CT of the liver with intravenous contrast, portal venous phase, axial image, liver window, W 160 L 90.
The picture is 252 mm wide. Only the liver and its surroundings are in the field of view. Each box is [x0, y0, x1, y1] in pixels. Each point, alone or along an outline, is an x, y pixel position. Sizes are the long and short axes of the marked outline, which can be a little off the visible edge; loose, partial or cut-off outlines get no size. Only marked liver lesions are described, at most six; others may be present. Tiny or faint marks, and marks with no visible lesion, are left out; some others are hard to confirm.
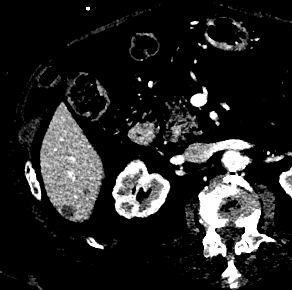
Two focal liver lesions are marked on this slice. (1) 13 by 11 mm rounded hypoattenuating, poorly enhancing lesion in the right lobe, toward the back, subcapsular, outline 63,206 72,207 75,210 74,215 69,218 64,217 61,213 61,209. (2) Hypoattenuating lesion, 5 mm, in the right lobe, within [84, 189, 89, 194]. Lesion 2 is too small to characterize. Lesion 1 measures about 45 HU against about 105 HU in the liver around it. It is well defined.